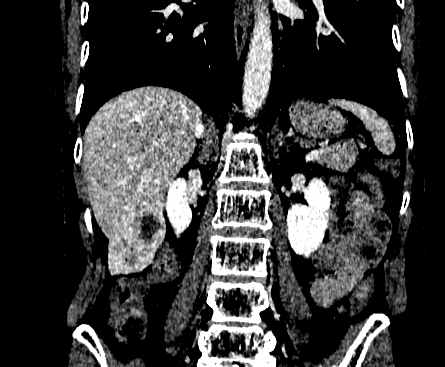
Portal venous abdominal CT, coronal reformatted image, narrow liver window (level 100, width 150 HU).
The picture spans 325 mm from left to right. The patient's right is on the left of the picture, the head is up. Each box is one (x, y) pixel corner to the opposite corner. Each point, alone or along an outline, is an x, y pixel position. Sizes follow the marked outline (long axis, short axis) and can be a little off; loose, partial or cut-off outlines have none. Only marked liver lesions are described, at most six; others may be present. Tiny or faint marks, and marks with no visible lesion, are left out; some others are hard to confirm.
There is a hypoattenuating lesion in the right liver lobe. Position: (150, 226).